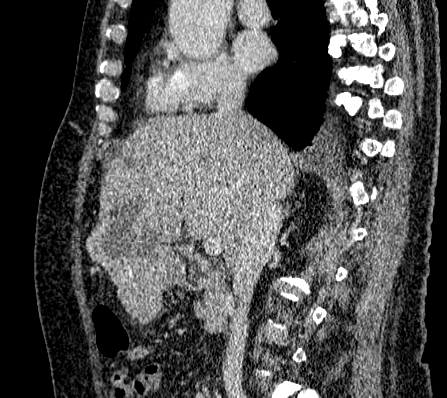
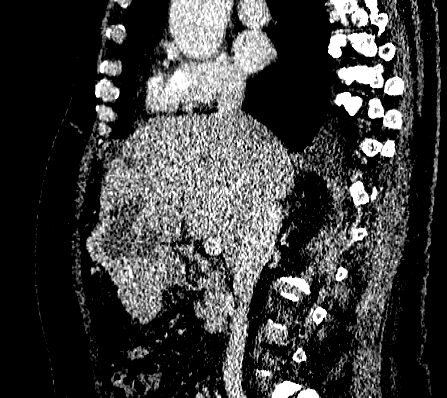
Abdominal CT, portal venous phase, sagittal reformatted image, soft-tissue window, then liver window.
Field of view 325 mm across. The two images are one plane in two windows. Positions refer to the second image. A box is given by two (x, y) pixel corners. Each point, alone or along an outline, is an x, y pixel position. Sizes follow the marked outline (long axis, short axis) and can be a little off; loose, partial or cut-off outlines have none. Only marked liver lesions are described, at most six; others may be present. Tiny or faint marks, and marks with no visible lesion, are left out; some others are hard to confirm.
{"findings": "Two focal liver lesions are marked on this plane. (1) Large hypoattenuating mass lesion, in the left lobe, subcapsular, at (125, 231). (2) Hypoattenuating, poorly enhancing lesion in the left lobe, at (131, 160). This plane passes near its edge.", "appearance": "Lesion 1 is hypoattenuating to the liver parenchyma by about 40 HU (45 versus 85 HU). It is partially enhancing, ranging from about 5 to 105 HU.", "impression": "Two liver lesions in the left lobe on this plane."}